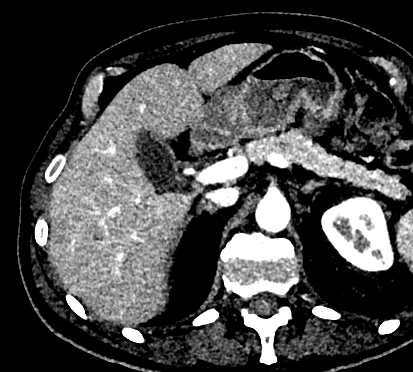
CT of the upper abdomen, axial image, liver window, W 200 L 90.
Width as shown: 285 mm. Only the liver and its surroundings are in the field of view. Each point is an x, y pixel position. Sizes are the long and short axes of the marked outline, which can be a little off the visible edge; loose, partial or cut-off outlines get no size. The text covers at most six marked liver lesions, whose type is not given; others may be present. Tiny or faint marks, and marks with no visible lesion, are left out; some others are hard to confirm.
A hypoattenuating focal lesion is seen in the right lobe. It is larger on the slices above. Location on the image: (97, 237).